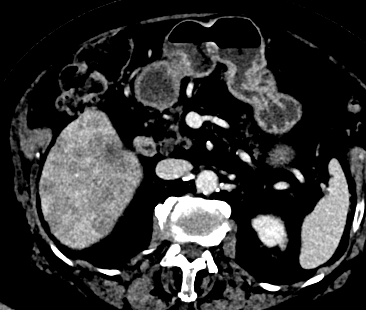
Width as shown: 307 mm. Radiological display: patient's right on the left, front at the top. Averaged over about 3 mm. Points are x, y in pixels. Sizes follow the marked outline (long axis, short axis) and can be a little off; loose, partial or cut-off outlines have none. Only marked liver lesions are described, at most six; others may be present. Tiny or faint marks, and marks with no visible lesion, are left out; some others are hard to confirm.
CT of the upper abdomen, portal venous phase, transverse slice, narrow liver window (level 70, width 180 HU).
At least five marked liver lesions are seen on this slice. (1) Hypoattenuating lesion, mostly in the right hepatic lobe, at (107, 150). (2) Round hypoattenuating lesion, 17 x 16 mm, in the right lobe, toward the back, subcapsular, at (102, 224). (3) Round hypoattenuating lesion in the right hepatic lobe, at (48, 187). This slice passes near its upper end. (4) Hypoattenuating focal lesion in the right lobe, at (107, 195). (5) Hypoattenuating lesion, 7 x 5 mm, in the right lobe, at (60, 143). Lesion 1's attenuation is about 70 HU; the adjacent liver is about 90 HU. It may consist of adjoining lesions.